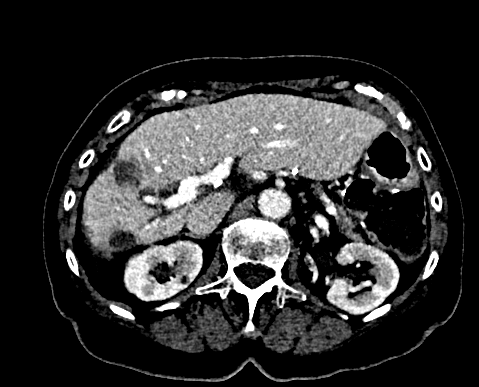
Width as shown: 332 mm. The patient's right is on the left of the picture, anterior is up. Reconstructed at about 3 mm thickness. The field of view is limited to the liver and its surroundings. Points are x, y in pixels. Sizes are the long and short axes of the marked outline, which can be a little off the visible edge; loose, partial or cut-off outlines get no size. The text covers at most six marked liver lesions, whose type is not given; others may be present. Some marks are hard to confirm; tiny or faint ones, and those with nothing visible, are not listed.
CT of the liver, portal venous phase, axial slice, narrow liver window (level 90, width 150 HU).
- Findings: Two marked liver lesions are seen on this slice. (1) 21 by 19 mm round hypoattenuating, poorly enhancing lesion in the right lobe, at (125, 172). (2) 18 by 14 mm ovoid hypoattenuating, poorly enhancing lesion in the right hepatic lobe, posteriorly, at (121, 240).
- Appearance: Lesion 1's attenuation is about 50 HU; the adjacent liver is about 105 HU.
- Impression: Multiple liver lesions in the right lobe, up to 2.1 cm here.